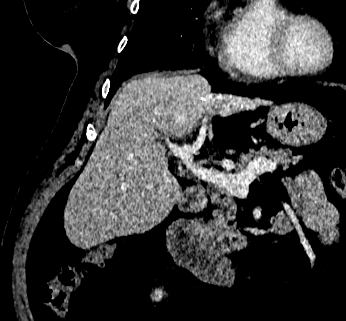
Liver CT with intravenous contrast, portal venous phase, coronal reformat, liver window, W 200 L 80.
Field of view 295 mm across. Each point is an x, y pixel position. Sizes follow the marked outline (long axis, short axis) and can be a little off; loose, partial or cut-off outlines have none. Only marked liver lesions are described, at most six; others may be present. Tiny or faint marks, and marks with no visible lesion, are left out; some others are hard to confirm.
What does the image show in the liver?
No marked lesion here. Liver attenuation is about 90 HU.